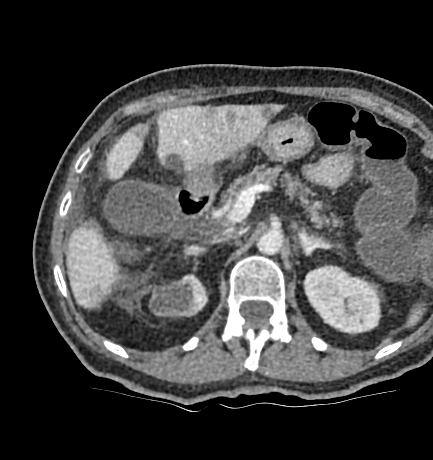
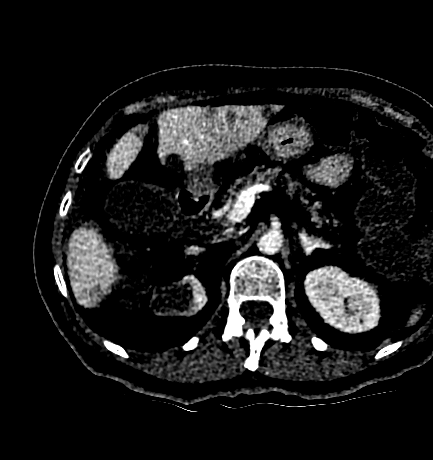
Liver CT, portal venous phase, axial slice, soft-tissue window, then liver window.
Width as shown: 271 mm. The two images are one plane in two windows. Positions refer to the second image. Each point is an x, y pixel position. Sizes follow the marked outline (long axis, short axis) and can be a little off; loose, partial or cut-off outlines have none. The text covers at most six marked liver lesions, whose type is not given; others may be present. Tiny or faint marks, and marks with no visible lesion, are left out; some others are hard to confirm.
This slice shows at least three marked liver lesions. (1) Rounded hypoattenuating lesion, 12 x 10 mm, in the liver, abutting the liver capsule, at (173, 162). (2) Hypoattenuating, poorly enhancing focal lesion, in the left lobe, at (267, 112). (3) Hypoattenuating lesion, 5 mm, in the left liver lobe, at (231, 116). Lesion 3 is too small to characterize. Lesion 1's attenuation is about 15 HU; the adjacent liver is about 125 HU.